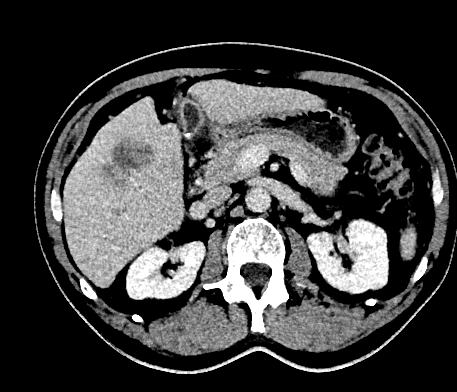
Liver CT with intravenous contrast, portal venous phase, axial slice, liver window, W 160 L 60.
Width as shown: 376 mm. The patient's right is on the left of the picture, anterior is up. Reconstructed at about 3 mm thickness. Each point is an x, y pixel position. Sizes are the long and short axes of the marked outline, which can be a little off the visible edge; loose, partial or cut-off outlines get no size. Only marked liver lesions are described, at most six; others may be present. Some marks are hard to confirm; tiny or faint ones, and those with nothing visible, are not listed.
{"findings": "A lobulated poorly enhancing, hypoattenuating lesion is seen in the right lobe. This slice passes near its lower end.", "appearance": "Its attenuation is about 50 HU; the adjacent liver is about 90 HU. It could be a cluster of lesions or two adjacent lesions that have merged.", "position": "It lies at (126, 155).", "impression": "Lobulated poorly enhancing, hypoattenuating lesion in the right lobe."}